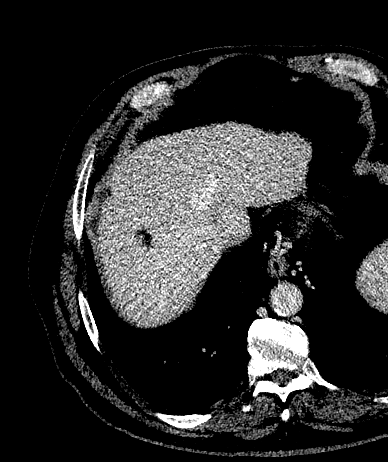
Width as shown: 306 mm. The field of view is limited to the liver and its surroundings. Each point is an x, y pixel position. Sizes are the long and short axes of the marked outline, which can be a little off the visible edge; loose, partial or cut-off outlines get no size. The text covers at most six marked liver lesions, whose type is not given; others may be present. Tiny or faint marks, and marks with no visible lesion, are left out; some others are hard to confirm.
Portal venous liver CT, transverse slice, liver window, W 160 L 70.
On this image: This slice shows an ovoid hypoattenuating focal lesion in the right hepatic lobe, about 1.5 x 1.0 cm. It measures about 10 HU against about 90 HU in the liver around it. Its margin is well defined.
Impression: Ovoid hypoattenuating focal lesion in the right hepatic lobe, up to 1.5 cm here.